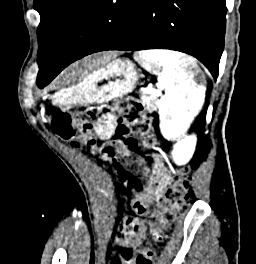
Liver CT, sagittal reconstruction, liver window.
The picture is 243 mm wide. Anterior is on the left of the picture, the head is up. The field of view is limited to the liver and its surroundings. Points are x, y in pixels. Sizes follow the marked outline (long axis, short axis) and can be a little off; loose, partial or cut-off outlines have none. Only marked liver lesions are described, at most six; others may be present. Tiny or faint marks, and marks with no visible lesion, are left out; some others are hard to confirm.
Description: Hypoattenuating mass in the left liver lobe. It is hypoattenuating to the liver parenchyma by about 30 HU (65 versus 95 HU). It lies at (74, 73).
Impression: Hypoattenuating mass in the left liver lobe.